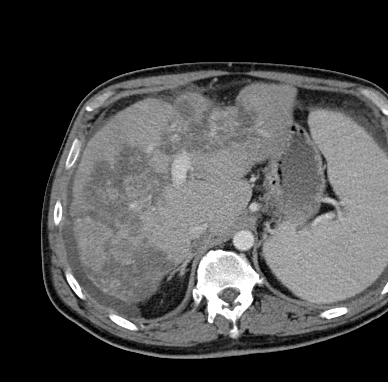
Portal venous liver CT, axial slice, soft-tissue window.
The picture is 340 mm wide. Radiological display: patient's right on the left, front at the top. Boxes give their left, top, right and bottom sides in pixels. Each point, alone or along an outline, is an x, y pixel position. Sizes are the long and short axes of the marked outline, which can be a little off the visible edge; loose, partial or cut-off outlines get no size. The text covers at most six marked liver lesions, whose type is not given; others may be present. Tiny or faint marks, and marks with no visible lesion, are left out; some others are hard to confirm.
This slice shows two marked areas that join into one lesion outside it. (1a) Large lobulated poorly enhancing, hypoattenuating part, mostly in the right hepatic lobe, at (108, 190). (1b) Large hypoattenuating part mostly in the left hepatic lobe, at (220, 126). Part 1a's attenuation is about 50 HU; the adjacent liver is about 80 HU. It could be a cluster of lesions or two adjacent lesions that have merged.